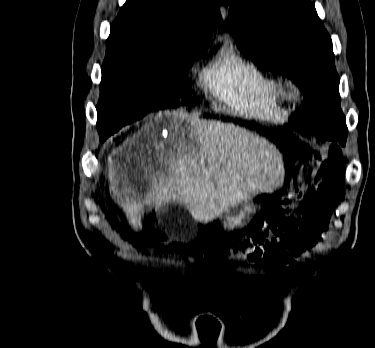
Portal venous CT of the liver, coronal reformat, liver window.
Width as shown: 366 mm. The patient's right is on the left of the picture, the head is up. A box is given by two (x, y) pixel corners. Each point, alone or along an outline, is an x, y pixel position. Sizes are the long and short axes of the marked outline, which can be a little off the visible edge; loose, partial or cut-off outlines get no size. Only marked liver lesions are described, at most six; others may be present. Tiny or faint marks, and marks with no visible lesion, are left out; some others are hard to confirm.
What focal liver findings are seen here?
A lobulated hypoattenuating mass is seen in the liver; it measures about 10.2 x 5.6 cm overall on this plane.
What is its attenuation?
Its attenuation is about 50 HU; the adjacent liver is about 90 HU. It may consist of adjoining lesions. It contains markedly hyperattenuating material (over 500 HU) at (164, 132).
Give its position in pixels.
Its bounding box is (113, 115)-(199, 202).